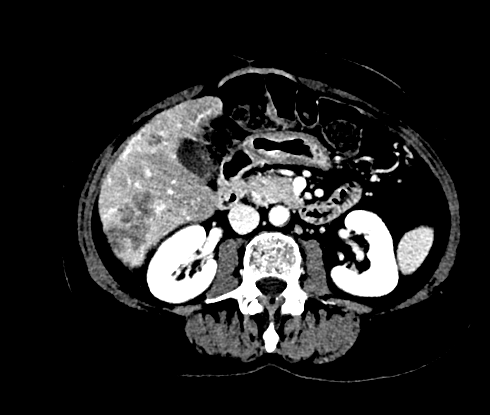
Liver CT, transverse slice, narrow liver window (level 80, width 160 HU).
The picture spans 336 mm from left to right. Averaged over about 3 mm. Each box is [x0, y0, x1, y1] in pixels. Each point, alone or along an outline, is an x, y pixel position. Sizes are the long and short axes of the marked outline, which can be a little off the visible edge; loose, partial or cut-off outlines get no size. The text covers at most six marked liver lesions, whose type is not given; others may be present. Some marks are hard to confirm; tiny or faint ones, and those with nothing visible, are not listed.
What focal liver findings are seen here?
This slice shows two marked liver lesions. (1) Ovoid hypoattenuating mass, 47 by 29 mm, in the right hepatic lobe, abutting the liver capsule, outline 136,192 148,192 152,196 152,215 150,218 147,242 141,250 126,249 117,252 112,248 106,230 107,227 118,218 119,209. (2) Hypoattenuating lesion, in the right liver lobe, anteriorly, at (155, 139). It is larger on the slices above.
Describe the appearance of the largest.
Lesion 1 is hypoattenuating to the liver parenchyma by about 30 HU (80 versus 110 HU).